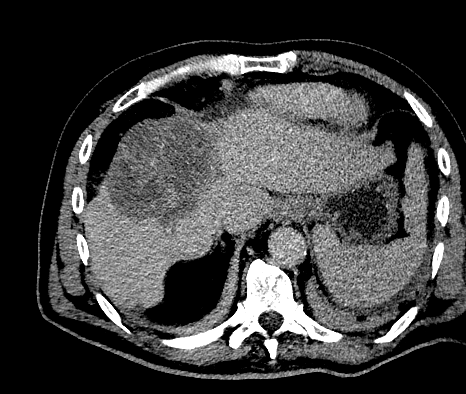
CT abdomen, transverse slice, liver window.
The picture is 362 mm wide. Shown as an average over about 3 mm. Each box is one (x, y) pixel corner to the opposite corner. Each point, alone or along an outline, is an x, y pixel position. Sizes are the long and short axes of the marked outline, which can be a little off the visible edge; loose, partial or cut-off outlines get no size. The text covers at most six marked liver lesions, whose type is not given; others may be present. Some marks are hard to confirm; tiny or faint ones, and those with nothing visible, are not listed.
Description: This slice shows a hypoattenuating mass lesion mainly in the right lobe, about 94 x 81 mm. Its attenuation is about 40 HU; the adjacent liver is about 70 HU. Location on the image: (106, 118) to (217, 225).
Impression: Hypoattenuating mass lesion mainly in the right lobe, 9.4 cm on this slice.